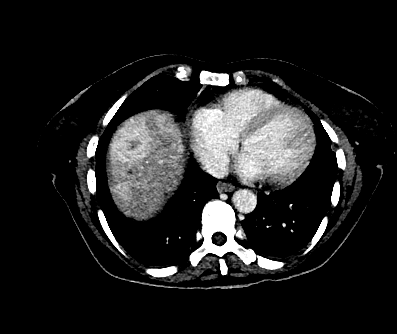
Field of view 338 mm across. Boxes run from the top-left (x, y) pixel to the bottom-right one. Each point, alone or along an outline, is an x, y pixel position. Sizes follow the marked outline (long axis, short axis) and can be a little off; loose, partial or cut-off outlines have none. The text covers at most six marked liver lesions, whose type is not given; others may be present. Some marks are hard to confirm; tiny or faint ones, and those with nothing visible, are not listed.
CT of the upper abdomen with intravenous contrast, portal venous phase, axial slice, liver window.
FINDINGS: There is a faintly hyperattenuating lesion in the right hepatic lobe. It measures about 120 HU against about 110 HU in the liver around it. It lies at (132, 145).
Summary: Faintly hyperattenuating lesion in the right hepatic lobe on this slice.